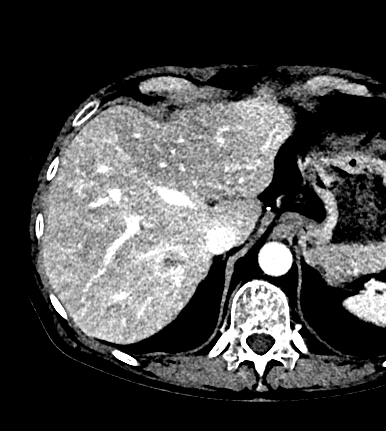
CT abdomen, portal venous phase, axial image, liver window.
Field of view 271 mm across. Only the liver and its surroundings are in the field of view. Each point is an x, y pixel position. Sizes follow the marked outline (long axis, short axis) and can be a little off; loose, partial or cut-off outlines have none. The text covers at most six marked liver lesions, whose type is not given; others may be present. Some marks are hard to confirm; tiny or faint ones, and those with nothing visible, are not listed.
A hypoattenuating lesion is seen in the right hepatic lobe; it measures about 1.3 x 1.0 cm on this slice. It is hypoattenuating to the liver parenchyma by about 40 HU (85 versus 125 HU). It lies at (171, 260).